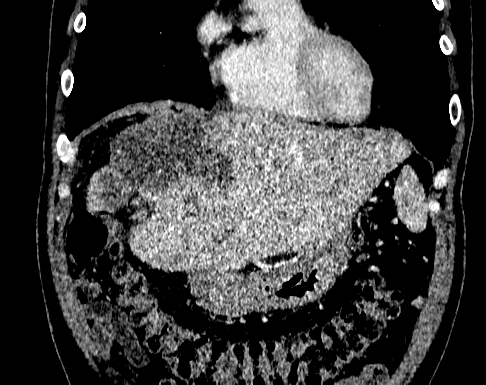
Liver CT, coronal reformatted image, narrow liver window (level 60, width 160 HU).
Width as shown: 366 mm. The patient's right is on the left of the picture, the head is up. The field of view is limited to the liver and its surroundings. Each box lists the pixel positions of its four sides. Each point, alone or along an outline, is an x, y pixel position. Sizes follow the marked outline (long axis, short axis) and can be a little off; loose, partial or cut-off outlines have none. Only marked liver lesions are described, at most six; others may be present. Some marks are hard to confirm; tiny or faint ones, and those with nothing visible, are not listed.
There are at least three marked areas on this plane; they are parts of at least two liver lesions. (1a) Lobulated hypoattenuating part in the liver, 10.7 x 5.6 cm overall, within left=92, top=113, right=233, bottom=209. (1b) Hypoattenuating part in the left liver lobe, at (227, 232). (2) Hypoattenuating focal lesion in the right liver lobe, at (146, 205). Part 1a measures about 35 HU against about 75 HU in the liver around it. Its outline is notched, as when neighboring lesions touch.